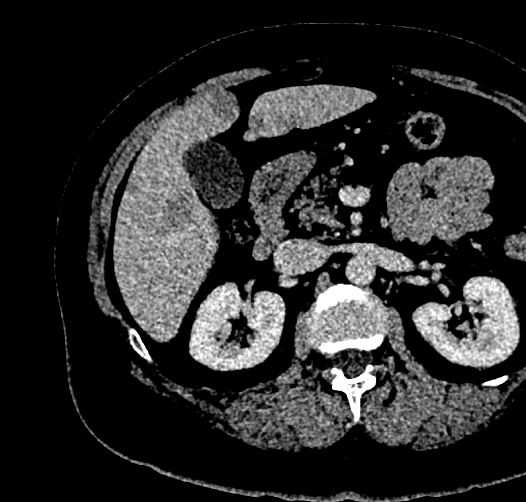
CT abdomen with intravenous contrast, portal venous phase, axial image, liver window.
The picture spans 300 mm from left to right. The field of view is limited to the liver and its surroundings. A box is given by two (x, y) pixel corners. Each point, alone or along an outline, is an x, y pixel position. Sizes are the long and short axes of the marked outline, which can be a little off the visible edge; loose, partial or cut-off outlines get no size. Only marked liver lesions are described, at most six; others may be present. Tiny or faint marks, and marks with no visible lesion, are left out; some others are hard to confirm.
This slice shows at least two marked liver lesions. (1) Ovoid hypoattenuating focal lesion, in the right liver lobe, at (178, 211). It is larger on the slices above. (2) Faintly hypoattenuating lesion in the left lobe, at (290, 119). It is larger on the slices above. Lesion 1 is hypoattenuating to the liver parenchyma by about 20 HU (60 versus 80 HU).